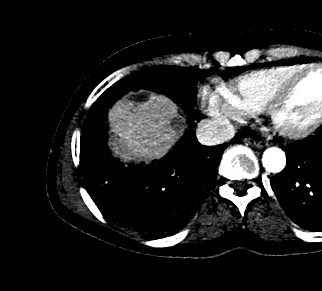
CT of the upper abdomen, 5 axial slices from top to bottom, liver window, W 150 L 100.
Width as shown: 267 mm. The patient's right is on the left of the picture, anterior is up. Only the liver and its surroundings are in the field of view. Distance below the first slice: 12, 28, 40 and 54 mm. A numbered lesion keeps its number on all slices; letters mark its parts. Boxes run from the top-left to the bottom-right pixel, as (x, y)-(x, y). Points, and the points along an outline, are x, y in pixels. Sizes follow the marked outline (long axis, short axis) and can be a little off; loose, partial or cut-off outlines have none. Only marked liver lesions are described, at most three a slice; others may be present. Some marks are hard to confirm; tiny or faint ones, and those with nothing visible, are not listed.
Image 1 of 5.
Two focal liver lesions are marked on this slice. (1) 17 x 12 mm ovoid hypoattenuating lesion in the right hepatic lobe, toward the front, within (130, 90)-(149, 104). (2) Rounded hypoattenuating focal lesion, in the right hepatic lobe, at (177, 123). This slice passes near its upper end. Lesion 1 measures about 40 HU against about 100 HU in the liver around it.
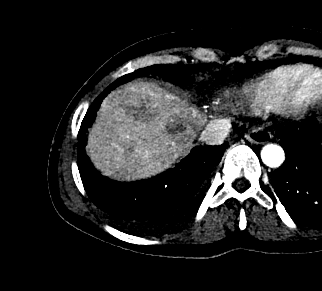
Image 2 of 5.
Two marked liver lesions are seen on this slice. (2) Hypoattenuating lesion, mostly in the right hepatic lobe, at (182, 128). (1) Hypoattenuating lesion, in the right liver lobe, anteriorly, at (142, 111). Lesion 2 is hypoattenuating to the liver parenchyma by about 20 HU (85 versus 105 HU).
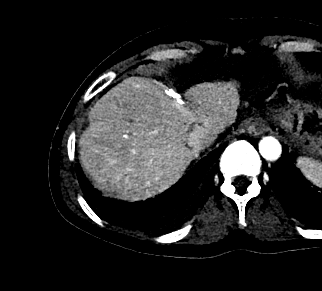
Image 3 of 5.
(3) A hypoattenuating focal lesion is seen in the right liver lobe. Its attenuation is about 50 HU; the adjacent liver is about 105 HU. Location on the image: (84, 123).
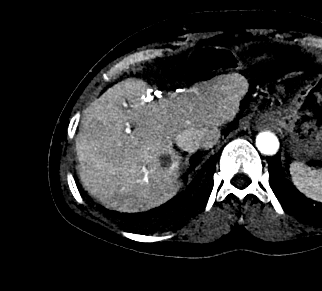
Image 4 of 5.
(4) There is a rounded hypoattenuating lesion in the right lobe, measuring about 12 x 11 mm. It is hypoattenuating to the liver parenchyma by about 45 HU (60 versus 105 HU). Position: (159, 154)-(172, 167).
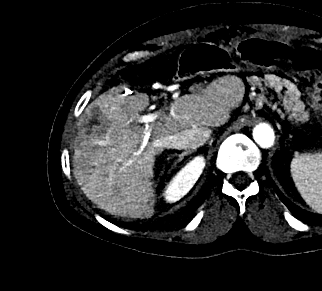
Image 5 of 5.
(5) A rounded hypoattenuating lesion is seen in the right lobe; it measures about 26 x 24 mm on this slice. It is hypoattenuating to the liver parenchyma by about 25 HU (80 versus 105 HU). Position: (82, 107)-(109, 137).
Impression: Five liver lesions are marked in the scan in the right lobe.